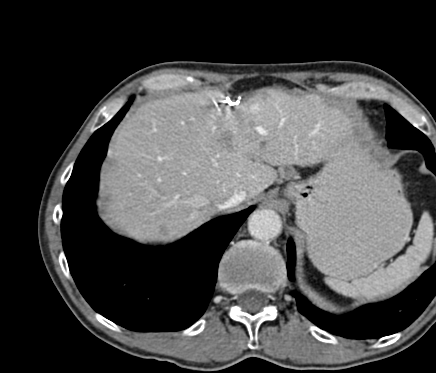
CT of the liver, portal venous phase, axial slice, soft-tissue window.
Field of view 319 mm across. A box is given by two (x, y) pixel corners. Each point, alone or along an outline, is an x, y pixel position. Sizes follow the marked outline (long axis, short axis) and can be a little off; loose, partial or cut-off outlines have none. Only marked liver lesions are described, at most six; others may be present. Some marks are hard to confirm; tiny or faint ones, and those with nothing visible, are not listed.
- Findings: This slice shows four marked liver lesions. (1) 16 x 11 mm oval hypoattenuating lesion in the left lobe, within (219, 131)-(236, 151). (2) 6 mm hypoattenuating lesion in the left lobe, within (261, 91)-(267, 99). (3) Hypoattenuating focal lesion, 6 mm, in the right lobe, within (160, 226)-(166, 233). (4) 5 mm hypoattenuating lesion in the left hepatic lobe, within (260, 141)-(265, 146). Lesions 2, 3 and 4 are too small to characterize.
- Appearance: Lesion 1 is hypoattenuating to the liver parenchyma by about 35 HU (75 versus 110 HU).
- Impression: Multiple liver lesions in both lobes, up to 1.6 cm here. All are hypoattenuating to the liver.